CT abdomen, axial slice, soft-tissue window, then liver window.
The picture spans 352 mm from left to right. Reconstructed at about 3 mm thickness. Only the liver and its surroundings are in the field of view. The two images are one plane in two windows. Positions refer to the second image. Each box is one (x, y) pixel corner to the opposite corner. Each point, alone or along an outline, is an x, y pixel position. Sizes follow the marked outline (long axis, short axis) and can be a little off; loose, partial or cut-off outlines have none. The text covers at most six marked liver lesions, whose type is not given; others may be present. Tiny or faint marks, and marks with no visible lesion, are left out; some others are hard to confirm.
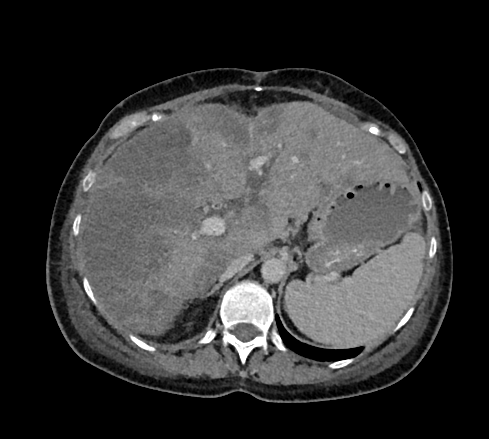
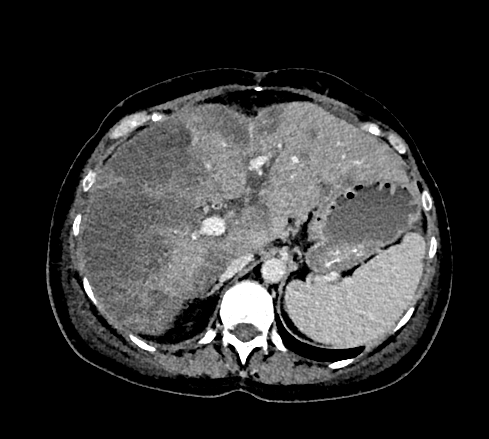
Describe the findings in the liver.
There are at least five marked areas on this slice; they are parts of at least four liver lesions. (1) Lobulated hypoattenuating lesion mainly in the right lobe, 14.6 x 7.0 cm overall, outline 161,124 181,125 188,130 189,151 198,172 183,200 186,211 180,216 156,218 148,225 164,235 173,249 170,261 143,286 173,297 178,305 156,317 145,312 117,317 98,299 87,277 83,235 110,165 138,135. (2a) Hypoattenuating part in the left hepatic lobe, at (271, 120). (2b) Hypoattenuating part, in the left liver lobe, at (228, 125). (3) Hypoattenuating lesion, in the left hepatic lobe, at (325, 190). It is larger on the slices above. (4) Hypoattenuating lesion in the left hepatic lobe, at (313, 133).
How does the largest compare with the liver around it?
Lesion 1's attenuation is about 30 HU; the adjacent liver is about 50 HU. It may consist of adjoining lesions.